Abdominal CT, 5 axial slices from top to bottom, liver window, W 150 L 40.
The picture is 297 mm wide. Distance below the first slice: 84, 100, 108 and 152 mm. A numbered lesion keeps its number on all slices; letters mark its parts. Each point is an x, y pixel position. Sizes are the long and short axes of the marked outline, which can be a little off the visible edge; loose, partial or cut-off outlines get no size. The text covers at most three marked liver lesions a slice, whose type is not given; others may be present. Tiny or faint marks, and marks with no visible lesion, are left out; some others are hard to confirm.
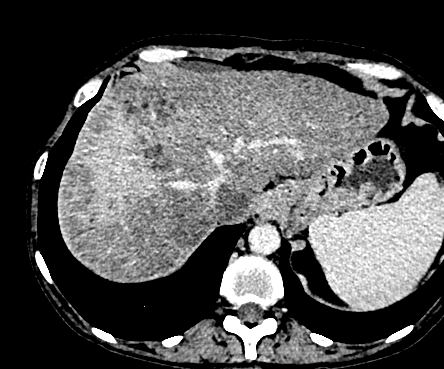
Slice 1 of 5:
There are at least three marked areas on this slice; they are parts of at least two liver lesions. (1a) 50 by 34 mm ovoid slightly hypoattenuating part in the liver, at (151, 104). (1b) Hypoattenuating part, in the liver, at (154, 155). (2) Hypoattenuating lesion in the liver, at (233, 203). It is larger on the slices below. Part 1a is hypoattenuating to the liver parenchyma by about 10 HU (45 versus 55 HU).
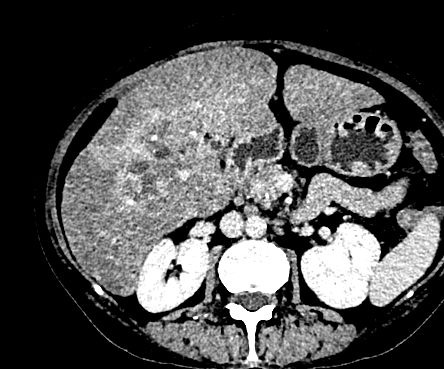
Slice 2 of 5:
One marked liver lesion appears as at least three separate parts on this slice. (2a) Large heterogeneous part mainly in the right lobe, at (91, 186). (2b) Hypoattenuating part, mostly in the right hepatic lobe, at (119, 127). (2c) Hypoattenuating part in the liver, at (183, 150). Part 2a may consist of adjoining lesions.
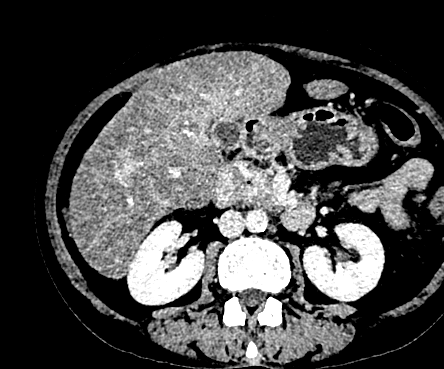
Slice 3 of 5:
One marked liver lesion appears as at least two separate parts on this slice. (2a) Large lobulated mildly hypoattenuating part mainly in the right lobe, subcapsular, at (110, 229). (2b) Faintly hypoattenuating part in the liver, at (195, 199). Part 2a's attenuation is about 45 HU; the adjacent liver is about 55 HU. It may consist of adjoining lesions.
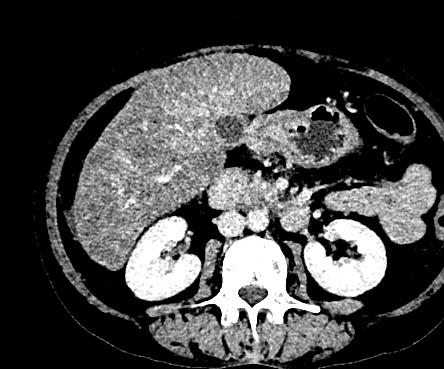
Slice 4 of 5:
Two focal liver lesions are marked on this slice. (2) Large heterogeneous mass lesion, mostly in the right hepatic lobe, abutting the liver capsule, at (143, 131). (3) Hypoattenuating focal lesion in the liver, at (209, 162). Lesion 2's outline is notched, as when neighboring lesions touch.
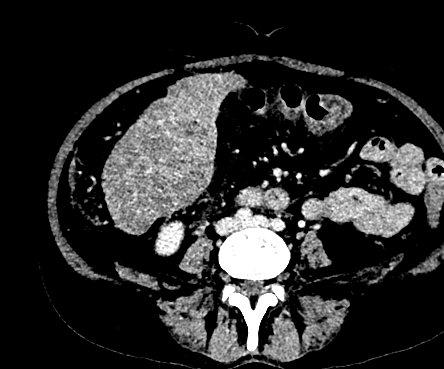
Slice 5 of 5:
(4) This slice shows a hypoattenuating lesion in the liver. It is hypoattenuating to the liver parenchyma by about 20 HU (45 versus 65 HU). Position: (193, 129).
Impression: Four marked liver lesions are seen on these slices in both lobes.